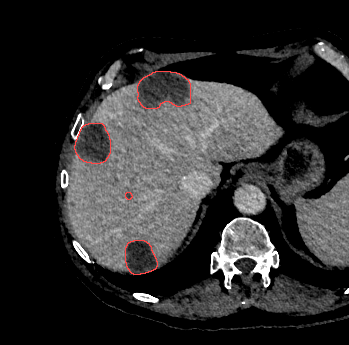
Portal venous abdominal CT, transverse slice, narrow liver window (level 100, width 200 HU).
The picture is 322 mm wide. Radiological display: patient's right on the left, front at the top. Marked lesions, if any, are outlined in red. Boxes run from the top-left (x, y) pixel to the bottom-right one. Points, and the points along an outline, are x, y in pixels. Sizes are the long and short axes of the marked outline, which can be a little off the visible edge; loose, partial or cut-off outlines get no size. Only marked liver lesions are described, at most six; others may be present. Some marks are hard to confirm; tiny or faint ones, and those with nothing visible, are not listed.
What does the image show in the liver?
This slice shows four marked liver lesions. (1) 50 x 34 mm hypoattenuating, poorly enhancing lesion in the liver, abutting the liver capsule, at (161, 86). (2) 37 x 32 mm round poorly enhancing, hypoattenuating lesion in the right lobe, at (93, 145). (3) Rounded hypoattenuating mass lesion, 33 x 29 mm, in the right hepatic lobe, posteriorly, subcapsular, at (139, 257). (4) 6 mm hypoattenuating lesion in the right hepatic lobe, at (128, 195).
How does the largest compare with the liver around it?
Lesion 1 measures about 45 HU against about 100 HU in the liver around it.